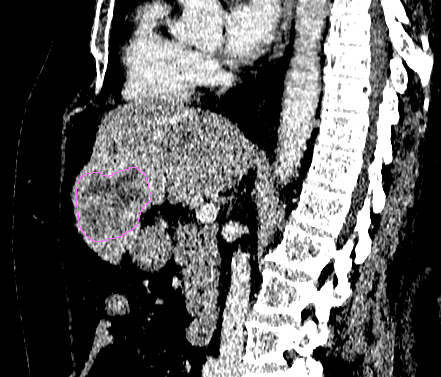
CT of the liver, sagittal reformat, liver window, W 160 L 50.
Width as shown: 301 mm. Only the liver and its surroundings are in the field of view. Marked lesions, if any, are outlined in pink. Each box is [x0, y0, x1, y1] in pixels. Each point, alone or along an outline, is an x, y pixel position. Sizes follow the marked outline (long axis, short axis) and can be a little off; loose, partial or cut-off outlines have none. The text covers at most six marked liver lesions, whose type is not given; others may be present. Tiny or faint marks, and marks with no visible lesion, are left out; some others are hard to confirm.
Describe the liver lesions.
A hypoattenuating lesion is seen in the left hepatic lobe; it measures about 5.7 x 4.9 cm on this plane.
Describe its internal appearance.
Its attenuation is about 45 HU; the adjacent liver is about 70 HU. It is heterogeneous, ranging from about 10 to 80 HU.